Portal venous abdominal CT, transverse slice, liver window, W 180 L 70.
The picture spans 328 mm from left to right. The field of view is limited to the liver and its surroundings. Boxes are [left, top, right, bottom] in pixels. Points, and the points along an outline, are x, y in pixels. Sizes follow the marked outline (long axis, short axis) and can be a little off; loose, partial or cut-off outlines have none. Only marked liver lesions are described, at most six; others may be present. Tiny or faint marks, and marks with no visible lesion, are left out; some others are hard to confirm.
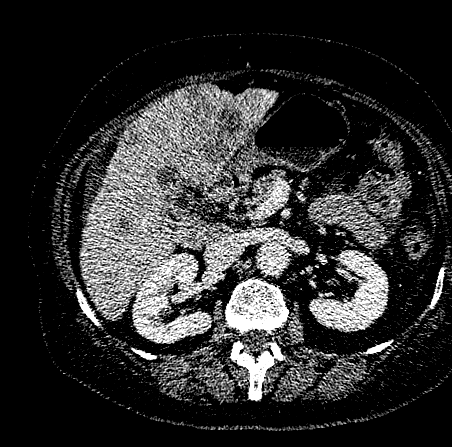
This slice shows at least five marked areas, which belong to at least four liver lesions. (1a) Lobulated hypoattenuating, poorly enhancing part, in the left lobe, at (231, 122). It is larger on the slices above. (2) Poorly enhancing, hypoattenuating mass lesion, in the liver, at (169, 178). (1b) Slightly hypoattenuating part, in the left hepatic lobe, at (202, 103). This slice passes near its lower end. (3) 14 x 11 mm poorly enhancing, hypoattenuating lesion in the right lobe, within [114, 217, 131, 233]. (4) Hypoattenuating lesion, in the liver, at (191, 235). Part 1a measures about 45 HU against about 80 HU in the liver around it. It may consist of adjoining lesions.